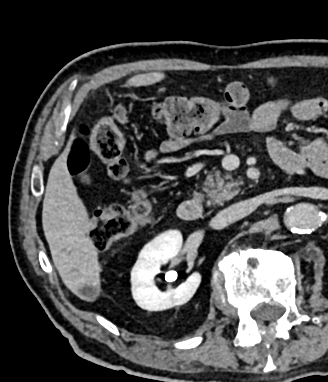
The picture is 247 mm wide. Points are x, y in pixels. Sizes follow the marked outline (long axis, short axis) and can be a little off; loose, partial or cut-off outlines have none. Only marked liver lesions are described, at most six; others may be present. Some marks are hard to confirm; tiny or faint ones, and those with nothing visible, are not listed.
Abdominal CT with intravenous contrast, portal venous phase, axial image, soft-tissue window.
There is an ovoid hypoattenuating focal lesion in the right lobe, posteriorly, abutting the liver capsule, measuring about 1.4 x 1.0 cm. It is hypoattenuating to the liver parenchyma by about 85 HU (20 versus 105 HU). Position: (87, 291).